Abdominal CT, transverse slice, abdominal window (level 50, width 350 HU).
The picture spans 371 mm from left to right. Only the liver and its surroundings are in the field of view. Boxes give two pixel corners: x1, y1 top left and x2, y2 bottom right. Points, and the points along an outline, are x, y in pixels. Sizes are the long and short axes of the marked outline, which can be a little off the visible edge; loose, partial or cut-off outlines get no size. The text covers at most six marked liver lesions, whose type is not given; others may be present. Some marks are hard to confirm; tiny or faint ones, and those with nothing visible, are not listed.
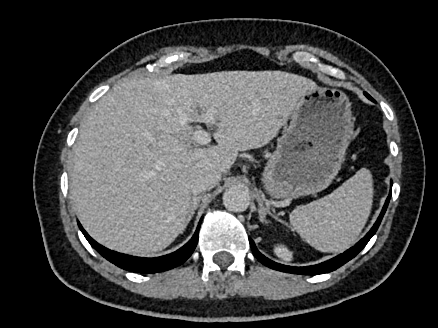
This slice shows a hypoattenuating lesion in the left lobe, about 4 mm. It is too small to characterize. It lies within x1=277 y1=115 x2=281 y2=118.